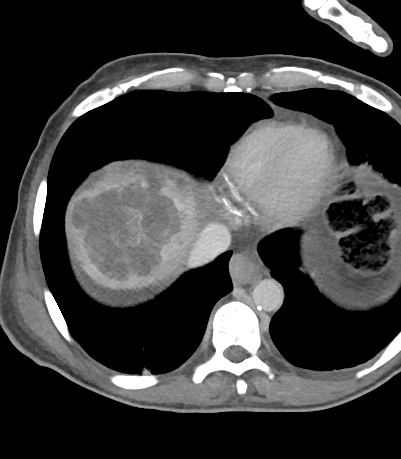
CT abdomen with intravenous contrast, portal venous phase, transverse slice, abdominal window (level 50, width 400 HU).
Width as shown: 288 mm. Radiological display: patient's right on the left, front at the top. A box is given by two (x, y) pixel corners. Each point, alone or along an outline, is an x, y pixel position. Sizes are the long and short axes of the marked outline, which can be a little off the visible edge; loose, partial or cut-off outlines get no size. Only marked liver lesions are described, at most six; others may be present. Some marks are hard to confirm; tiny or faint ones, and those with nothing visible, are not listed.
Description: One marked liver lesion appears as three separate parts on this slice. (1a) Lobulated hypoattenuating, poorly enhancing part mostly in the right hepatic lobe, 84 x 74 mm overall, outline (121, 164) (144, 166) (159, 173) (164, 178) (160, 193) (172, 200) (182, 217) (179, 230) (160, 247) (159, 262) (148, 274) (132, 274) (117, 279) (104, 274) (91, 261) (84, 233) (71, 223) (70, 215) (77, 201) (142, 179) (141, 174) (133, 170) (119, 170) (117, 166). (1b) Hypoattenuating part in the left hepatic lobe, at (204, 200). (1c) Hypoattenuating, poorly enhancing part, in the liver, at (181, 182). Part 1a's attenuation is about 45 HU; the adjacent liver is about 95 HU. It could be a cluster of lesions or two adjacent lesions that have merged.